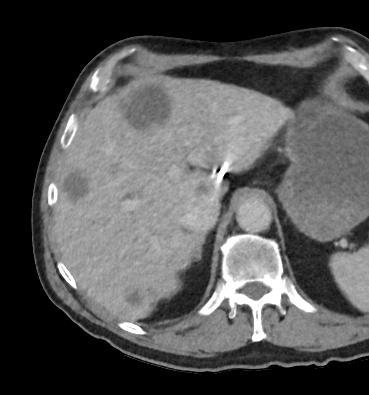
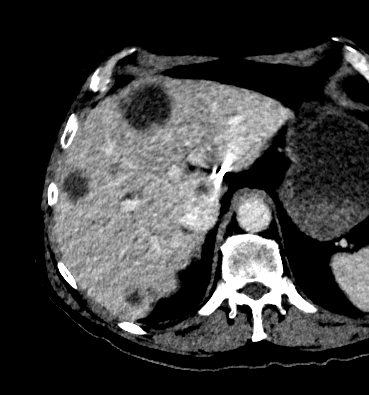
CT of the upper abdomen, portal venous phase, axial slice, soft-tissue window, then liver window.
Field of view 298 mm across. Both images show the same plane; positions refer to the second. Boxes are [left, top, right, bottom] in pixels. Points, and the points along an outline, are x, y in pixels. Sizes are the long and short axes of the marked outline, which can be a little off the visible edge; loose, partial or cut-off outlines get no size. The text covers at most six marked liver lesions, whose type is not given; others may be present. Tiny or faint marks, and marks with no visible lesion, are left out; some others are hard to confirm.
Four marked liver lesions are seen on this slice. (1) Rounded hypoattenuating focal lesion, 44 x 39 mm, in the liver, within [118, 82, 171, 130]. (2) Hypoattenuating lesion, 26 x 22 mm, in the right hepatic lobe, within [62, 170, 88, 201]. (3) 17 x 14 mm rounded hypoattenuating, poorly enhancing lesion in the right hepatic lobe, toward the back, within [126, 287, 143, 305]. (4) Hypoattenuating lesion, in the right hepatic lobe, at (114, 167). It is larger on the slices below. Lesion 1 is hypoattenuating to the liver parenchyma by about 65 HU (15 versus 80 HU).